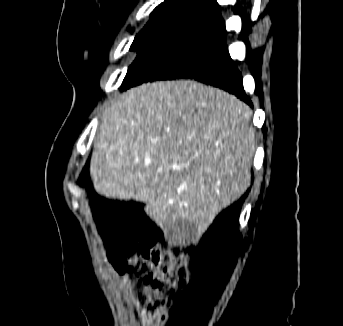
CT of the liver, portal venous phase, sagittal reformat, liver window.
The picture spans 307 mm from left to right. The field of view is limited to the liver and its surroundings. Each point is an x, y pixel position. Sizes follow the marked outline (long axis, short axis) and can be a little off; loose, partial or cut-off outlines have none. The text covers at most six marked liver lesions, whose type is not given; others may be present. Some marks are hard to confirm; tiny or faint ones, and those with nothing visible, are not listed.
FINDINGS: A hypoattenuating focal lesion is seen in the right lobe; it measures about 29 by 22 mm on this plane. It measures about 50 HU against about 75 HU in the liver around it.
IMPRESSION: Hypoattenuating focal lesion in the right lobe, 2.9 cm on this plane.